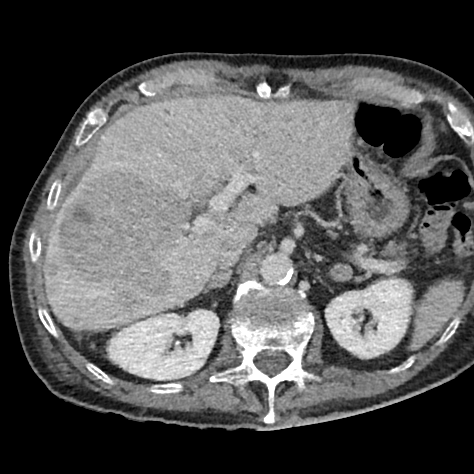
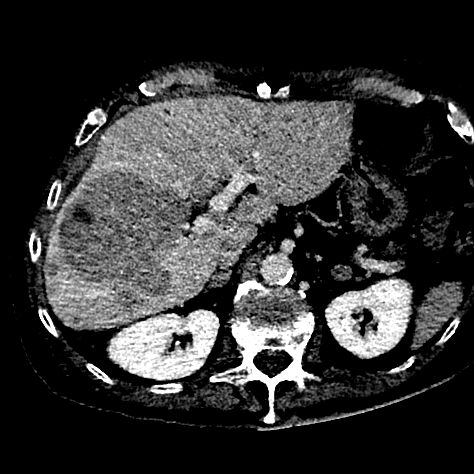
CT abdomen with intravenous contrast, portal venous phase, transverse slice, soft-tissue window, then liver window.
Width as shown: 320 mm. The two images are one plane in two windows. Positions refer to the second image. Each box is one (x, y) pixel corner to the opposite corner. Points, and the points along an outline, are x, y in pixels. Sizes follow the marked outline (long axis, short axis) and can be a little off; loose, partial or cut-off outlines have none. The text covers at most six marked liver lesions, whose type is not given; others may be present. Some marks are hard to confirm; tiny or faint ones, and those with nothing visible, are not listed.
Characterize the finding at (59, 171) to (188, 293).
Hypoattenuating lesion in the right lobe, about 92 x 89 mm. It is hypoattenuating to the liver parenchyma by about 30 HU (95 versus 125 HU).
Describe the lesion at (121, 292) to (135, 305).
Hypoattenuating focal lesion in the right liver lobe, about 11 x 8 mm. It measures about 95 HU against about 120 HU in the liver around it.
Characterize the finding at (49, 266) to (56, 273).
Hypoattenuating lesion in the right liver lobe, about 6 mm. At this size it is too small to characterize.